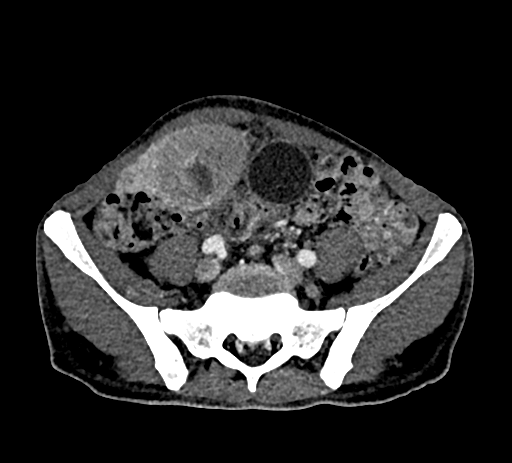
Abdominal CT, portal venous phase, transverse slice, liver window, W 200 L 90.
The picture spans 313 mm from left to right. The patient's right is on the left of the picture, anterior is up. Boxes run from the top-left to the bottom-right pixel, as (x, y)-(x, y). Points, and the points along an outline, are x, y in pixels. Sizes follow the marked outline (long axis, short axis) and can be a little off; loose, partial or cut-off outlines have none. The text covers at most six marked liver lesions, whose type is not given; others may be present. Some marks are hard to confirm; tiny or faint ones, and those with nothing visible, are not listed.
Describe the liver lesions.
There is a large mass in the liver.
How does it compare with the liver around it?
It shows heterogeneous contrast enhancement, from about 50 to 100 HU.
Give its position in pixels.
It lies at (200, 164).